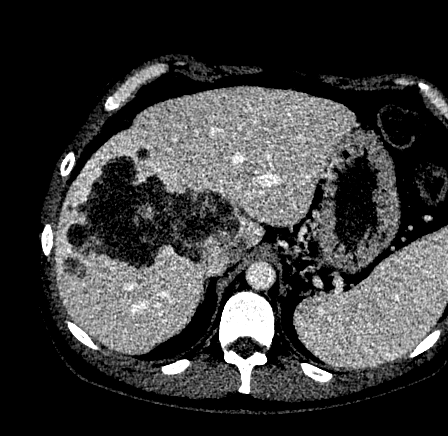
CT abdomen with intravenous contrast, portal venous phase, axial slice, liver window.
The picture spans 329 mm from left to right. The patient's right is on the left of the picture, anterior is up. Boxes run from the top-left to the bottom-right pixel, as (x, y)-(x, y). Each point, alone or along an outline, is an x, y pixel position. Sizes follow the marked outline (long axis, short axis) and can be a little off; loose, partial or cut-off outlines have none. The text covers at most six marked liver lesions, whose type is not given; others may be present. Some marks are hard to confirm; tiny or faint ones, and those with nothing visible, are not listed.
This slice shows three marked areas, which belong to two liver lesions. (1a) Lobulated hypoattenuating part in the liver, 132 x 76 mm overall, within (67, 157)-(246, 266). (1b) 17 x 12 mm oval hypoattenuating part in the right lobe, within (64, 259)-(83, 276). (2) 9 mm hypoattenuating lesion in the liver, within (137, 148)-(148, 159). Lesion 2 is too small to characterize. Part 1a is hypoattenuating to the liver parenchyma by about 75 HU (40 versus 115 HU). It is partially enhancing. It may consist of adjoining lesions. It is well circumscribed.